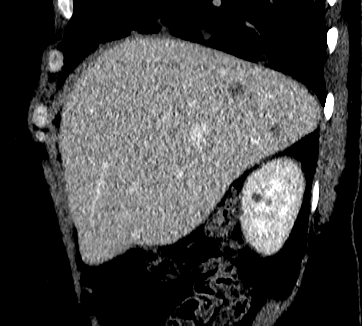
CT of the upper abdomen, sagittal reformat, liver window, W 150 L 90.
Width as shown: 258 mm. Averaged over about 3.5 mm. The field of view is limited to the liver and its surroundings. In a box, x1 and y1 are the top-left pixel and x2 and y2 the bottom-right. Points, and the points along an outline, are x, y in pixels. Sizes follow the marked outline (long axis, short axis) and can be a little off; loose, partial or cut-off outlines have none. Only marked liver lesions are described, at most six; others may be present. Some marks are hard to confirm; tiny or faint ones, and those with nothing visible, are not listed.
FINDINGS: Two marked liver lesions are seen on this plane. (1) 1.1 x 1.0 cm hypoattenuating lesion in the right hepatic lobe, within x1=229 y1=83 x2=243 y2=95. (2) 0.8 cm hypoattenuating lesion in the right lobe, posteriorly, within x1=269 y1=125 x2=279 y2=135. At this size, lesion 2 is too small to characterize. Lesion 1 is hypoattenuating to the liver parenchyma by about 35 HU (65 versus 100 HU).
Conclusion: Two liver lesions in the right lobe, the largest 1.1 cm on this plane.